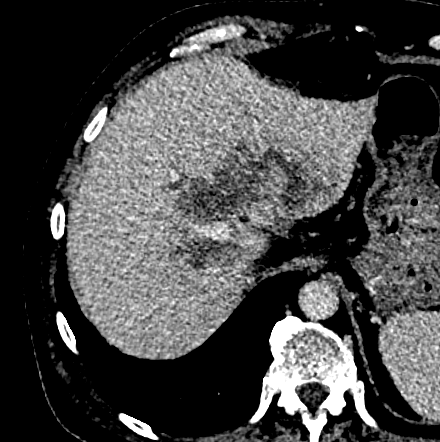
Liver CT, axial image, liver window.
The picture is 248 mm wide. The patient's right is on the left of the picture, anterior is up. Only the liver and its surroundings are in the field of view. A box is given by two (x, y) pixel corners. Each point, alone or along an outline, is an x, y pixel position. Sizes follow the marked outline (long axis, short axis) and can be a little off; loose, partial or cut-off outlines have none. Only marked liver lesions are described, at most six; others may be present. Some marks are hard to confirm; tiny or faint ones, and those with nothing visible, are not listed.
Findings: There is a large lobulated hypoattenuating lesion in the liver. It measures about 60 HU against about 90 HU in the liver around it. It is heterogeneous, ranging from about 30 to 100 HU. It may consist of adjoining lesions. Location on the image: (274, 186).
Conclusion: Large lobulated hypoattenuating lesion in the liver on this slice.